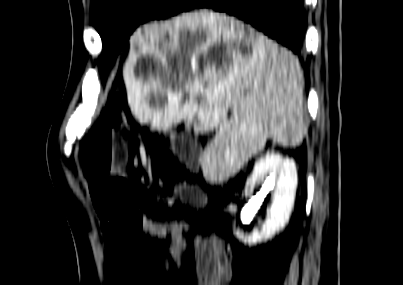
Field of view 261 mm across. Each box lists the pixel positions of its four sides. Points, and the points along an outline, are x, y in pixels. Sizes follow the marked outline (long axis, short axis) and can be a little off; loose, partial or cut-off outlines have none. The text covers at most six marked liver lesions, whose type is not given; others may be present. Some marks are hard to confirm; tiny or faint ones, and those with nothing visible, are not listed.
Liver CT, sagittal reconstruction, narrow liver window (level 70, width 150 HU).
- Findings: This plane shows a large lobulated hypoattenuating mass mostly in the right hepatic lobe.
- Appearance: It is hypoattenuating to the liver parenchyma by about 40 HU (65 versus 105 HU). It is heterogeneous, ranging from about 35 to 100 HU. Its outline is notched, as when neighboring lesions touch.
- Position: (179, 59).
- Impression: Large lobulated hypoattenuating mass mostly in the right hepatic lobe.